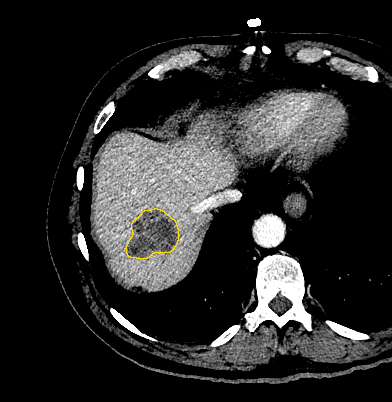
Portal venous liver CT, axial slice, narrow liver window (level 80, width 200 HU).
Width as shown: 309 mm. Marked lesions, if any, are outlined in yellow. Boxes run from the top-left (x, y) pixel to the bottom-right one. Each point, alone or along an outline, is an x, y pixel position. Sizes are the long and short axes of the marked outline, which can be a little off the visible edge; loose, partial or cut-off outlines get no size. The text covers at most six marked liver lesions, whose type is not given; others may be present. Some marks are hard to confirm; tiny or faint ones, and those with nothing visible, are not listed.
FINDINGS: This slice shows a hypoattenuating, poorly enhancing mass in the right hepatic lobe, about 45 x 37 mm. Its attenuation is about 50 HU; the adjacent liver is about 105 HU. It is well defined.
Impression: Hypoattenuating, poorly enhancing mass, 4.5 cm, in the right hepatic lobe.